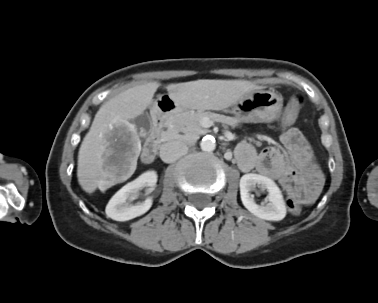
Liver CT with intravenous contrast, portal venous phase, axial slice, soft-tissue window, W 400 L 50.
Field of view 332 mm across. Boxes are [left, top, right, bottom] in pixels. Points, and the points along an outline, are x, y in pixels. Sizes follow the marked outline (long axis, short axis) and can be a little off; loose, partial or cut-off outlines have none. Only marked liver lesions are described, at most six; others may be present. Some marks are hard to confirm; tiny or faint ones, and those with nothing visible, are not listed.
FINDINGS: There is an ovoid hypoattenuating, poorly enhancing mass in the right liver lobe, measuring about 48 by 28 mm. It is hypoattenuating to the liver parenchyma by about 55 HU (55 versus 110 HU). Its bounding box is [102, 124, 135, 178].
Conclusion: Ovoid hypoattenuating, poorly enhancing mass in the right liver lobe, up to 4.8 cm here.